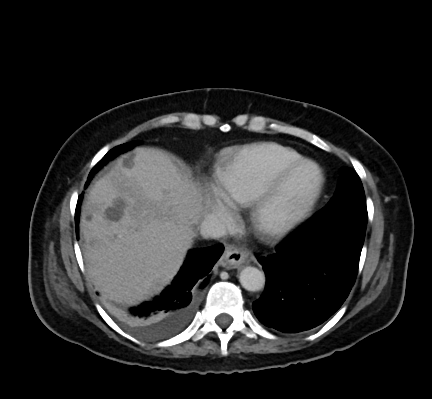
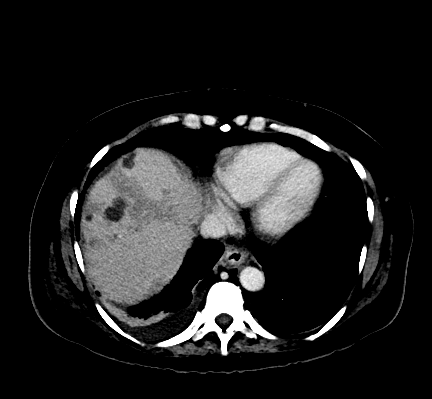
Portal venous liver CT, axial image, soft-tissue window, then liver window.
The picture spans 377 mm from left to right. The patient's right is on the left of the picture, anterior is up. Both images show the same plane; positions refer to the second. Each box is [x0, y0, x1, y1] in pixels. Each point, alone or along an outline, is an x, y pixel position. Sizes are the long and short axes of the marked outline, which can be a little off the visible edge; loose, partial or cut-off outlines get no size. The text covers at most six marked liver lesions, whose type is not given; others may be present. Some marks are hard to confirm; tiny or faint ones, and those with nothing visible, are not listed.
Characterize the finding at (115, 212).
Oval hypoattenuating lesion in the right lobe. It is larger on the slices below. It is hypoattenuating to the liver parenchyma by about 60 HU (15 versus 75 HU). Its margin is well defined.
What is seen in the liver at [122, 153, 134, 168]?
Ovoid hypoattenuating lesion in the liver, about 14 by 11 mm. Its attenuation is about 20 HU; the adjacent liver is about 85 HU. It is well circumscribed.
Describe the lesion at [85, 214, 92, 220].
Hypoattenuating lesion in the right hepatic lobe, about 7 mm. It is too small to characterize.